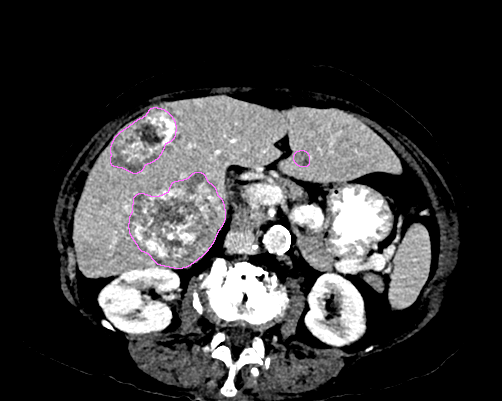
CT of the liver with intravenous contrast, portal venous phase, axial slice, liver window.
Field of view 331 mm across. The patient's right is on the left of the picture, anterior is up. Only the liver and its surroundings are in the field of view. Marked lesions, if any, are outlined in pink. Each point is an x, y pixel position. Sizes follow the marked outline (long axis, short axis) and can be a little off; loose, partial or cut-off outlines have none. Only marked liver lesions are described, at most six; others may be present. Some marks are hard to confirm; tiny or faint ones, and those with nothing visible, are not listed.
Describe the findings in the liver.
There are three marked areas on this slice; they are parts of two liver lesions. (1a) Part with heterogeneous contrast enhancement, 66 by 59 mm, in the liver, abutting the liver capsule, at (177, 228). (1b) Ovoid part with heterogeneous contrast enhancement, 50 by 28 mm, in the liver, at (141, 143). (2) 11 by 10 mm round hypoattenuating focal lesion in the left liver lobe, at (301, 158).
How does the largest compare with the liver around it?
Part 1a ranges from about 75 to 180 HU.